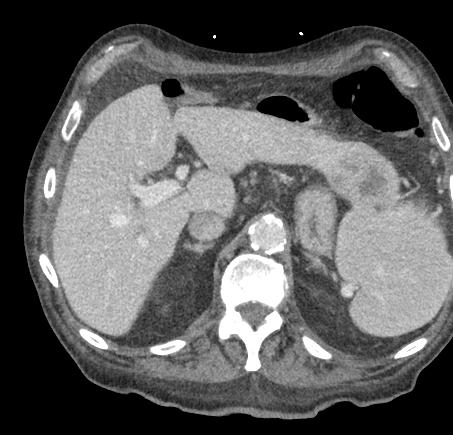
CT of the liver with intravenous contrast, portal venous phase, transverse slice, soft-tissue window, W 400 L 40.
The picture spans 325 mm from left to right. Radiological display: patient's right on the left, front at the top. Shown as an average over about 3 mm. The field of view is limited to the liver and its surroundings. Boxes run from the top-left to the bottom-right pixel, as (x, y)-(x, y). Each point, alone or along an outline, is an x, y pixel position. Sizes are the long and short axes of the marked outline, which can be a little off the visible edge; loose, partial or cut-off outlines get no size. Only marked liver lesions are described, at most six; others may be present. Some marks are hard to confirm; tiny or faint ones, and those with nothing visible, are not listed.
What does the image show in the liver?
A hypoattenuating mass lesion is seen in the left liver lobe, subcapsular; it measures about 4.8 x 3.8 cm on this slice.
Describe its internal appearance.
It measures about 95 HU against about 120 HU in the liver around it. It shows heterogeneous contrast enhancement, from about 45 to 120 HU.
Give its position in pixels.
Position: (333, 147)-(398, 203).